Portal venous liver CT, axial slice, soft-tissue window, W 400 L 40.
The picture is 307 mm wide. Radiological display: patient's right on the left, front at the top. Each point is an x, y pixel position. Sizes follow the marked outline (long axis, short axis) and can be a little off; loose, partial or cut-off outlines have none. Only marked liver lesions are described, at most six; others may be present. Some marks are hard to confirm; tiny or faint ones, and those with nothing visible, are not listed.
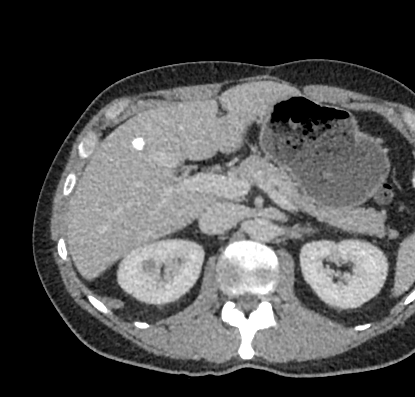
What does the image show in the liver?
There is a markedly hyperattenuating lesion in the right liver lobe, toward the front, measuring about 9 mm. At this size it is too small to characterize.
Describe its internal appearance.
A markedly hyperattenuating focus of over 300 HU lies within it.
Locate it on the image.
Position: (138, 143).